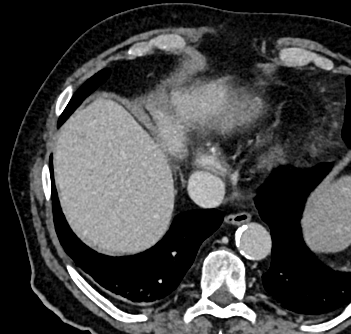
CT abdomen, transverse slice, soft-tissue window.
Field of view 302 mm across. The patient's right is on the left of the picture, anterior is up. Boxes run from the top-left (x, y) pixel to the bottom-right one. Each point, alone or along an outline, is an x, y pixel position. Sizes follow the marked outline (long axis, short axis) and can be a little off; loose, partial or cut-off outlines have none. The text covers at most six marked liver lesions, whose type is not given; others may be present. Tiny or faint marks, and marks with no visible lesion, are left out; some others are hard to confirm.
Description: Hypoattenuating lesion in the right liver lobe, about 0.5 cm. It is too small to characterize. Position: (80, 134) to (85, 139).
IMPRESSION: Hypoattenuating lesion, 5 mm, in the right liver lobe.